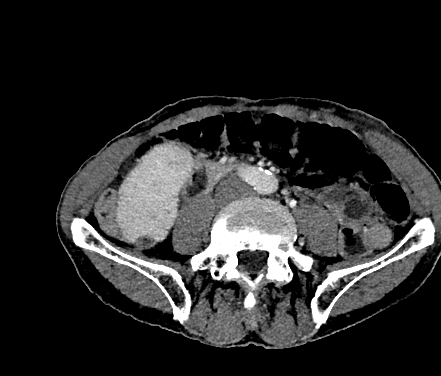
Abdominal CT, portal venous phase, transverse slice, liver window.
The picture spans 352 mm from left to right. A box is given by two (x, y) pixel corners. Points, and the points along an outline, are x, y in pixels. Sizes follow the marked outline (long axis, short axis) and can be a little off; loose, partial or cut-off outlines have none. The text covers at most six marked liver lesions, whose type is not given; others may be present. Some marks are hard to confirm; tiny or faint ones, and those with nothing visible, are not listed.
- Findings: There is a round hypoattenuating lesion in the right liver lobe, toward the back, subcapsular, measuring about 14 by 12 mm.
- Appearance: It is hypoattenuating to the liver parenchyma by about 60 HU (40 versus 100 HU).
- Position: (143, 236) (148, 236) (153, 240) (153, 245) (145, 250) (137, 246) (137, 240).
- Impression: Round hypoattenuating lesion in the right liver lobe, up to 1.4 cm here.